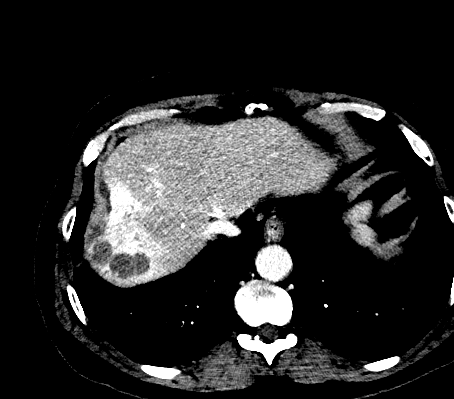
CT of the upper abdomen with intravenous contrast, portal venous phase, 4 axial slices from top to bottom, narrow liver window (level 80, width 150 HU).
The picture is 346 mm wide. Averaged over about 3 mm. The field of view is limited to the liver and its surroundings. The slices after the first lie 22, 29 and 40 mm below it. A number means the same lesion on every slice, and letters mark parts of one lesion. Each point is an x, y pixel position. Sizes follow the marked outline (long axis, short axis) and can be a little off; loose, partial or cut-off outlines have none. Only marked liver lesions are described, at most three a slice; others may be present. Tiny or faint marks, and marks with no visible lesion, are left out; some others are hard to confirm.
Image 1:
(1) A lobulated hypoattenuating mass lesion is seen in the right liver lobe, toward the back. It measures about 60 HU against about 125 HU in the liver around it. It could be a cluster of lesions or two adjacent lesions that have merged. Position: (124, 267).
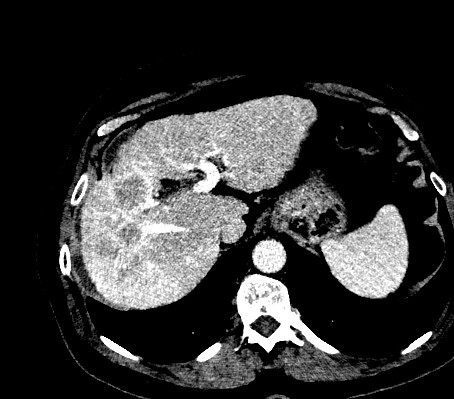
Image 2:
This slice shows two marked liver lesions. (2) 26 x 22 mm rounded hypoattenuating lesion in the right lobe, at (128, 192). (3) 16 x 15 mm rounded hypoattenuating lesion in the right hepatic lobe, at (130, 233). Lesion 2 is hypoattenuating to the liver parenchyma by about 30 HU (90 versus 120 HU).
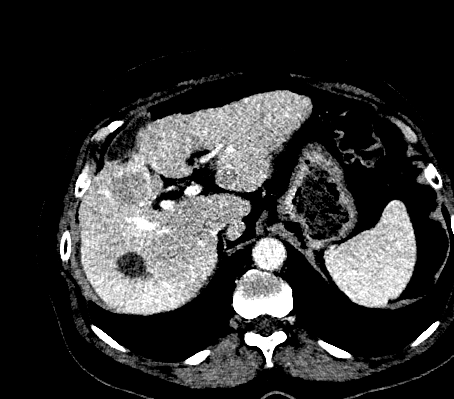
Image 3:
This slice shows at least two marked liver lesions. (2) Hypoattenuating lesion, 28 x 26 mm, in the right liver lobe, at (129, 189). (4) 27 x 20 mm oval hypoattenuating lesion in the right hepatic lobe, toward the back, at (132, 265). Lesion 2 measures about 90 HU against about 110 HU in the liver around it.
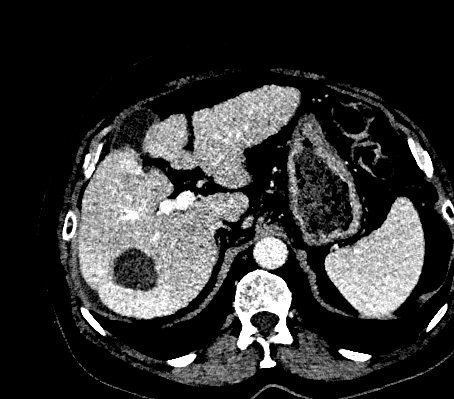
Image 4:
At least two marked liver lesions are seen on this slice. (4) 37 x 31 mm rounded hypoattenuating mass lesion in the right liver lobe, toward the back, at (133, 269). (2) Hypoattenuating lesion in the right liver lobe, at (130, 182). This slice passes near its lower end. Lesion 4 is hypoattenuating to the liver parenchyma by about 85 HU (30 versus 115 HU). Its margin is well defined.
Summary: These slices show four marked liver lesions in the right lobe. The largest by volume has a longest axial diameter of 37 mm over all slices, spans 35 mm from top to bottom and holds about 19 mL.